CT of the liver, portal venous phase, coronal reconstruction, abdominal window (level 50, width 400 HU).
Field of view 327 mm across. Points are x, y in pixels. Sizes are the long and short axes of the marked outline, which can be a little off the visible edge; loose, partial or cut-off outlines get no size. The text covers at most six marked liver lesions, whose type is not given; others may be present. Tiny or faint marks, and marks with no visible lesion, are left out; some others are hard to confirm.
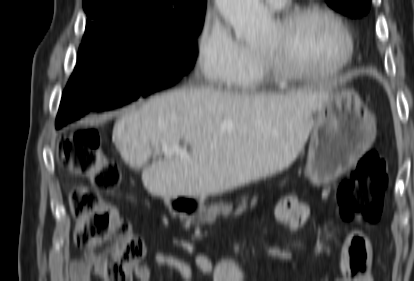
FINDINGS: This plane shows a hypoattenuating focal lesion in the liver, about 8 mm. It is too small to characterize. It lies at (315, 115).
Impression: Hypoattenuating focal lesion, 8 mm, in the liver.